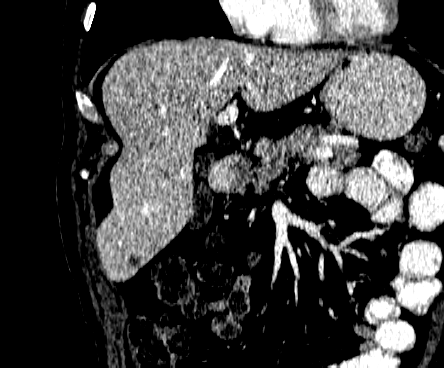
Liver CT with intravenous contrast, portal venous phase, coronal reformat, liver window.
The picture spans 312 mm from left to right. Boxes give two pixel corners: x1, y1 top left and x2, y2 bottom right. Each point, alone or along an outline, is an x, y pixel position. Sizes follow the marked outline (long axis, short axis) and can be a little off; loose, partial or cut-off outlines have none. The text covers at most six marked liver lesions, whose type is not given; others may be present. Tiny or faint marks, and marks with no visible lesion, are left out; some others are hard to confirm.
Description: There is a hypoattenuating lesion in the right lobe, measuring about 0.9 cm. It is too small to characterize. Its outline runs through 130,256 137,256 139,259 139,265 137,267 133,267 128,263.
Impression: Hypoattenuating lesion, 9 mm, in the right lobe.